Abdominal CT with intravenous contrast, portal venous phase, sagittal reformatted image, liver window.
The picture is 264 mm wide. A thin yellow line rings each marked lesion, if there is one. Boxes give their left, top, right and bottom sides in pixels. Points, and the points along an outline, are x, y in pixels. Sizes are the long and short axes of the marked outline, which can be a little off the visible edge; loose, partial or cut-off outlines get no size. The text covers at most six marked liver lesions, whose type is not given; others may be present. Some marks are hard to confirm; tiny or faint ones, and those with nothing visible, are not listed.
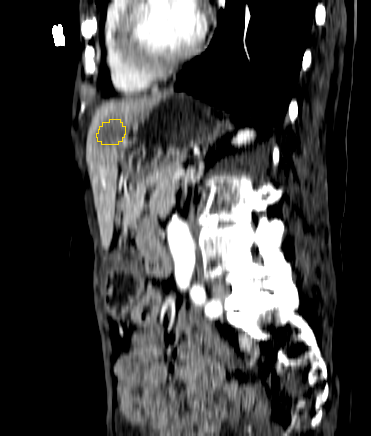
FINDINGS: Hypoattenuating lesion in the left lobe, about 21 by 16 mm. Its attenuation is about 80 HU; the adjacent liver is about 115 HU.
Conclusion: Hypoattenuating lesion in the left lobe, up to 2.1 cm here.